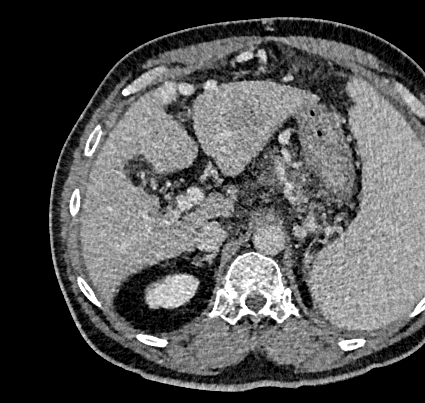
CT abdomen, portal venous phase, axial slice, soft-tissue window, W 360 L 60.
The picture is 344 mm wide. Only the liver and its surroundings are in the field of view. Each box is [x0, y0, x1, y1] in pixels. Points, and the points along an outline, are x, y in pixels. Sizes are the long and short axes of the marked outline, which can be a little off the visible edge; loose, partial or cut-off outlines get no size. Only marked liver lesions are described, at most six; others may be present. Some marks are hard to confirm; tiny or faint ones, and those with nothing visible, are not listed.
Description: A hypoattenuating lesion is seen in the left liver lobe. This slice passes near its lower end. Its attenuation is about 80 HU; the adjacent liver is about 100 HU. It lies at (247, 115).
Summary: Hypoattenuating lesion in the left liver lobe on this slice.